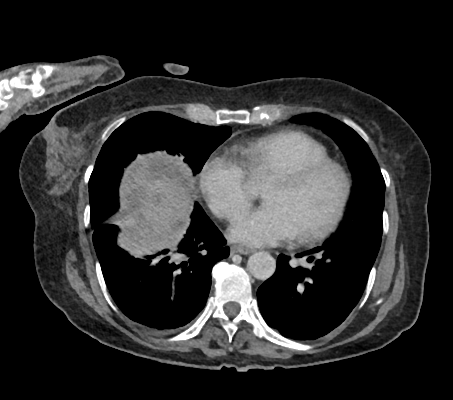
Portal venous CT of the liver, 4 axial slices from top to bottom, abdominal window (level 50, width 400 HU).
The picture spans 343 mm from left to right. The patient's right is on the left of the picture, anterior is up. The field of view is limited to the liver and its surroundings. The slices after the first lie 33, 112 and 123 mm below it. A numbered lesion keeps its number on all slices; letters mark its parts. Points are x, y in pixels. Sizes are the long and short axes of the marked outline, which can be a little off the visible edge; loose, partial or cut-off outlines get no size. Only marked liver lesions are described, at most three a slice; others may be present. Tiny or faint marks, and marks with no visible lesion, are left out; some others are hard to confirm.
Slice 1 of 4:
One marked liver lesion appears as at least two separate parts on this slice. (1a) Hypoattenuating part in the liver, at (158, 168). This slice passes near its upper end. (1b) Hypoattenuating part, in the liver, at (177, 226). This slice passes near its upper end. Part 1a is hypoattenuating to the liver parenchyma by about 25 HU (45 versus 70 HU). It may consist of adjoining lesions.
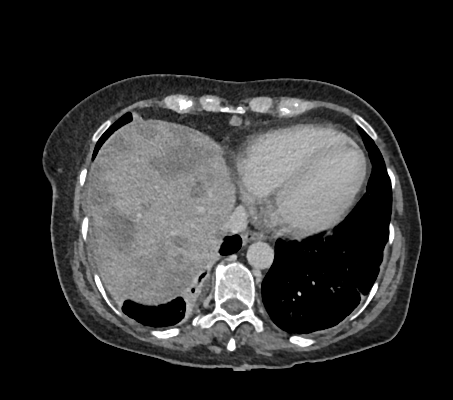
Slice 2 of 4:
There are at least three marked areas on this slice; they are parts of at least two liver lesions. (1a) Large hypoattenuating part, mainly in the right lobe, at (163, 271). (1b) Large hypoattenuating part, in the liver, at (179, 155). (2) 1.2 x 1.0 cm round poorly enhancing, hypoattenuating lesion in the liver, at (179, 242). Part 1a's attenuation is about 55 HU; the adjacent liver is about 75 HU. It may consist of adjoining lesions.
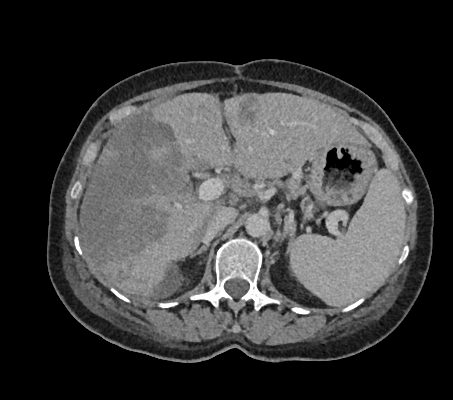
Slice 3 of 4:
At least two marked liver lesions are seen on this slice. (1) Lobulated poorly enhancing, hypoattenuating mass mainly in the right lobe, 13.2 x 7.2 cm overall, at (117, 221). (3) Ovoid poorly enhancing, hypoattenuating focal lesion, 2.3 x 1.7 cm, in the left liver lobe, at (249, 108). Lesion 1 measures about 35 HU against about 75 HU in the liver around it. It could be a cluster of lesions or two adjacent lesions that have merged.
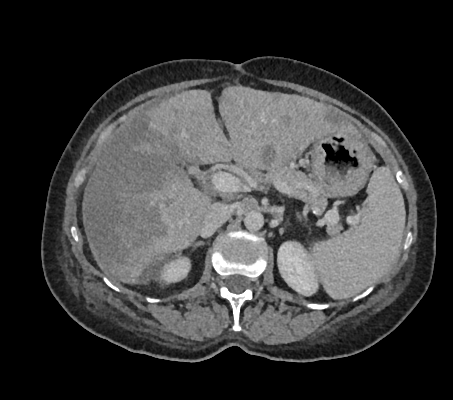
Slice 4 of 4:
This slice shows at least four marked liver lesions. (1) Poorly enhancing, hypoattenuating mass mostly in the right hepatic lobe, abutting the liver capsule, 12.4 x 6.4 cm overall, at (119, 220). (4) 1.6 x 1.3 cm poorly enhancing, hypoattenuating lesion in the left liver lobe, at (334, 117). (5) 1.5 x 1.2 cm poorly enhancing, hypoattenuating lesion in the left lobe, at (268, 155). Lesion 1 measures about 35 HU against about 70 HU in the liver around it. Its outline is notched, as when neighboring lesions touch.
Conclusion: Six marked liver lesions are seen on these slices in both lobes.